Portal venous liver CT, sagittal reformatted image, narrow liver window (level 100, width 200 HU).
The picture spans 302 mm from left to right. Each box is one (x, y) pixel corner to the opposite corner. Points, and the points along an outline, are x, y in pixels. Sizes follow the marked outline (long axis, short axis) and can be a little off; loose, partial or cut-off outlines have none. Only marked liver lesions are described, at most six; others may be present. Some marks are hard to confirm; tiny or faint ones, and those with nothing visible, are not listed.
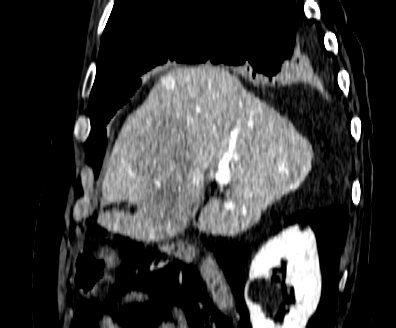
- Findings: This plane shows two marked liver lesions. (1) Large hypoattenuating lesion, in the right liver lobe, at (163, 146). (2) 10 x 8 mm round hyperattenuating lesion in the right liver lobe, within (162, 76) to (172, 86).
- Appearance: Lesion 1 is hypoattenuating to the liver parenchyma by about 20 HU (105 versus 125 HU).
- Impression: Two liver lesions in the right lobe on this plane.